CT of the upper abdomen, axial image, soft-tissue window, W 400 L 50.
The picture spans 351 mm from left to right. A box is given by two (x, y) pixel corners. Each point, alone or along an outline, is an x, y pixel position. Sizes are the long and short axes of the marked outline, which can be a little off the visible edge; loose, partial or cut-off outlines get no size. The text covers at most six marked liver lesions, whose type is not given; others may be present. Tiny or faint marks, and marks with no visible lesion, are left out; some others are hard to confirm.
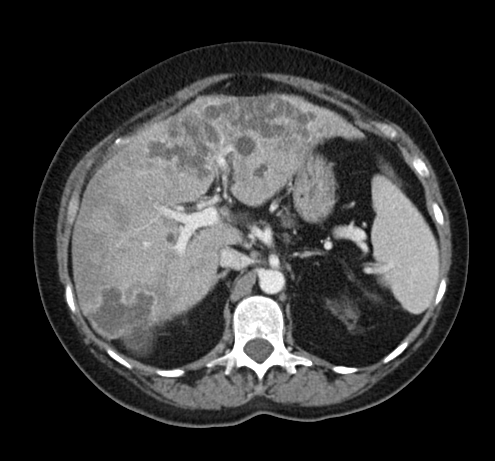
FINDINGS: There are at least six marked areas on this slice; they are parts of at least five liver lesions. (1) Large hypoattenuating mass lesion mostly in the left hepatic lobe, abutting the liver capsule, at (190, 139). (2a) Large hypoattenuating part, in the right lobe, at (128, 317). (2b) Hypoattenuating part, in the right hepatic lobe, at (99, 198). (3) 1.6 x 1.6 cm rounded hypoattenuating focal lesion in the left liver lobe, outline (242, 134) (250, 136) (255, 142) (254, 149) (248, 155) (241, 155) (234, 147) (235, 138). (4) 1.1 x 0.7 cm ovoid hypoattenuating lesion in the left liver lobe, outline (262, 164) (266, 166) (266, 169) (261, 177) (256, 176) (254, 171). (5) Hypoattenuating lesion, 0.6 cm, in the right hepatic lobe, within (168, 234)-(174, 241). At this size, lesion 5 is too small to characterize. Lesion 1 measures about 55 HU against about 100 HU in the liver around it. Its attenuation is heterogeneous, from about 20 to 110 HU. It could be a cluster of lesions or two adjacent lesions that have merged.
IMPRESSION: Multiple liver lesions in both lobes. All are hypoattenuating to the liver.